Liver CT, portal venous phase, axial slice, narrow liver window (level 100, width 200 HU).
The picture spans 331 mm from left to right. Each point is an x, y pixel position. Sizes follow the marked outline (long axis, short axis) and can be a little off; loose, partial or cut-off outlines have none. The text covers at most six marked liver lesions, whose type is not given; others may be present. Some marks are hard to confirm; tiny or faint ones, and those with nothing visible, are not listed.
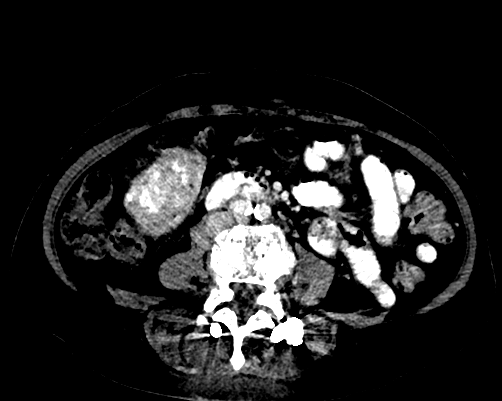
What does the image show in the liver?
This slice shows a lesion mainly in the right lobe, subcapsular. It is larger on the slices above.
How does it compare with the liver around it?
It shows heterogeneous contrast enhancement.
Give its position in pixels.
Location on the image: (158, 196).